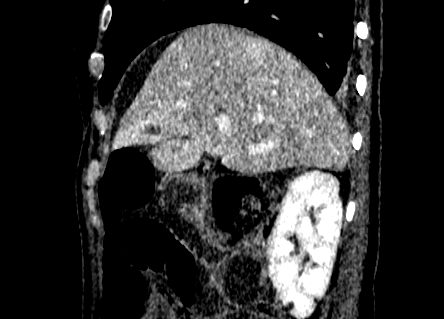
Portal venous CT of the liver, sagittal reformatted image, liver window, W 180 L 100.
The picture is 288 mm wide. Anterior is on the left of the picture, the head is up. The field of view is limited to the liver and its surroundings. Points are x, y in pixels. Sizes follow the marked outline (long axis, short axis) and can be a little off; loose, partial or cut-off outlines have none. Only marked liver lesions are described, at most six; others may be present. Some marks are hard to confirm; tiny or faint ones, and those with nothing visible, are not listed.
Findings: A hypoattenuating lesion is seen in the liver; it measures about 1.0 x 0.8 cm on this plane. It is hypoattenuating to the liver parenchyma by about 60 HU (65 versus 125 HU). Its margin is well defined. Location on the image: (151, 130).
IMPRESSION: Hypoattenuating lesion, 1.0 cm, in the liver.